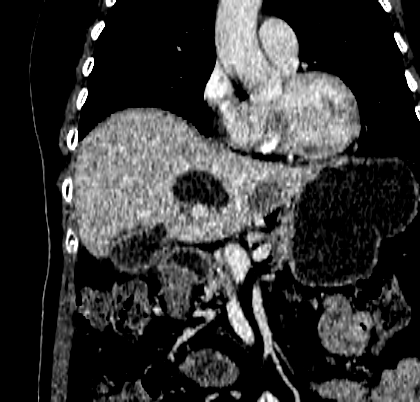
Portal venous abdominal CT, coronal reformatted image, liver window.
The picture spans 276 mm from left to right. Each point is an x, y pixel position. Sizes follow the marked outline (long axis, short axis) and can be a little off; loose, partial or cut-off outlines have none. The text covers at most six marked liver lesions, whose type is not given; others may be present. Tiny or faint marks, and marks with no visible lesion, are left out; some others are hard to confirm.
- Findings: Two focal liver lesions are marked on this plane. (1) 37 x 24 mm ovoid hypoattenuating lesion in the liver, at (193, 190). (2) 25 x 19 mm hypoattenuating focal lesion in the liver, at (264, 199).
- Appearance: Lesion 1 measures about 15 HU against about 115 HU in the liver around it. It is well defined.
- Impression: Multiple liver lesions, up to 3.7 cm here.